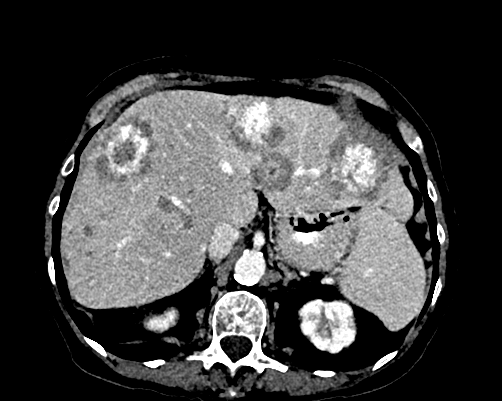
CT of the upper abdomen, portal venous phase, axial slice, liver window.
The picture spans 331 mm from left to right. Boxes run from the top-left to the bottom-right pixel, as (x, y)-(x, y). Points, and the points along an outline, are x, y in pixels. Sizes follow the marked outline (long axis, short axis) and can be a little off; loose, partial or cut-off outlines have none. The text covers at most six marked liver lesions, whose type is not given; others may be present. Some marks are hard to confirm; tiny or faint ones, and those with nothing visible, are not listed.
Six focal liver lesions are marked on this slice. (1) 55 x 51 mm rounded mass lesion with heterogeneous enhancement in the left lobe, within (323, 121)-(396, 201). (2) Mass lesion with heterogeneous enhancement, 68 x 37 mm, in the left hepatic lobe, within (227, 96)-(294, 191). (3) Mass with heterogeneous contrast enhancement, 47 x 37 mm, in the liver, within (95, 116)-(151, 182). (4) 9 mm hypoattenuating focal lesion in the liver, within (158, 198)-(171, 209). (5) 9 x 7 mm hypoattenuating focal lesion in the liver, within (182, 216)-(192, 227). (6) Hypoattenuating lesion, 7 mm, in the right liver lobe, within (84, 226)-(92, 235). At this size, lesion 6 is too small to characterize. Lesion 1's values run from about 75 to 190 HU.